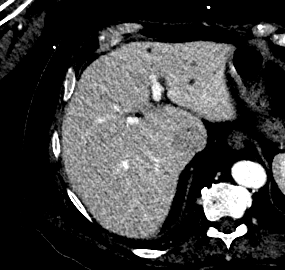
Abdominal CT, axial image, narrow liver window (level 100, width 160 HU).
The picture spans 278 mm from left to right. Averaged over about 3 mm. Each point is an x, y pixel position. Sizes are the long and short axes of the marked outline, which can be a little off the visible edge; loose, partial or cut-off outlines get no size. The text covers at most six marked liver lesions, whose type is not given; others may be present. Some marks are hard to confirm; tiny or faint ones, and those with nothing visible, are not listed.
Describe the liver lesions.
Three marked liver lesions are seen on this slice. (1) Hypoattenuating lesion in the left liver lobe, at (191, 81). This slice passes near its lower end. (2) Hypoattenuating lesion, 5 mm, in the liver, at (149, 50). (3) 3 mm hypoattenuating lesion in the left liver lobe, at (194, 63). At this size, lesions 2 and 3 are too small to characterize.